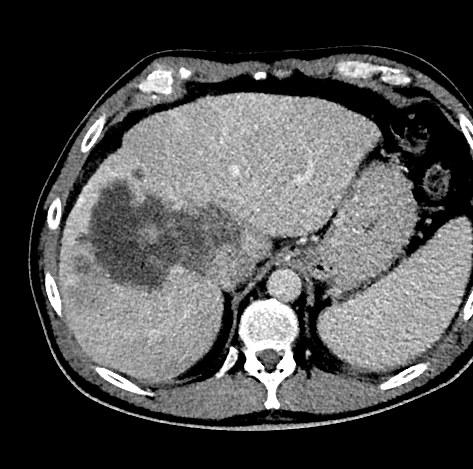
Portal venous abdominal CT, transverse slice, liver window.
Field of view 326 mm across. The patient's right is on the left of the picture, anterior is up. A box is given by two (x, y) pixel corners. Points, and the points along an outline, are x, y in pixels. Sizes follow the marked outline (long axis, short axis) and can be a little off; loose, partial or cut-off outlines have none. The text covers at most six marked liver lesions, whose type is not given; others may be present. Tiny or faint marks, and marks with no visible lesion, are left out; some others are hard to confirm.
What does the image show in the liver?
Two marked liver lesions are seen on this slice. (1) Hypoattenuating, poorly enhancing lesion mostly in the right hepatic lobe, 12.8 x 7.3 cm overall, within (75, 180)-(260, 290). (2) 0.8 cm hypoattenuating focal lesion in the right hepatic lobe, outline (136, 169) (141, 169) (143, 173) (142, 178) (138, 179) (133, 176) (132, 173). At this size, lesion 2 is too small to characterize.
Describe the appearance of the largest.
Lesion 1 measures about 35 HU against about 85 HU in the liver around it. It could be a cluster of lesions or two adjacent lesions that have merged.